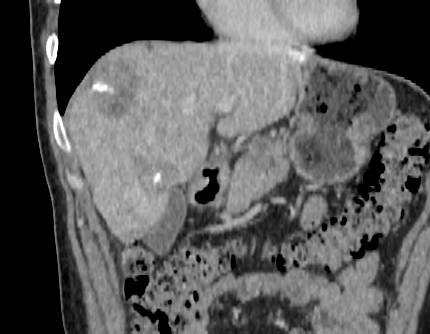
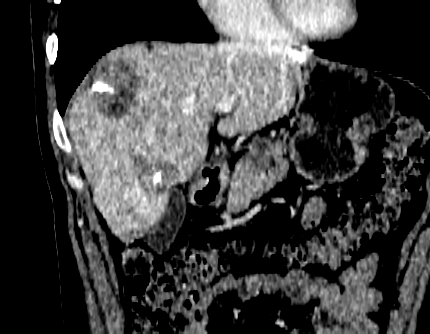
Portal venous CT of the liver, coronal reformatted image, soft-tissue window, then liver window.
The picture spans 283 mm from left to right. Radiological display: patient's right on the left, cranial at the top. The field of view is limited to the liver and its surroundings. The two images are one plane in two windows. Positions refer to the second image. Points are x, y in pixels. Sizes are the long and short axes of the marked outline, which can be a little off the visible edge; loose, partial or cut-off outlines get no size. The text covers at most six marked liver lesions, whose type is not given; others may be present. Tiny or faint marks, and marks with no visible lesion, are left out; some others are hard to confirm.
FINDINGS: This plane shows three marked liver lesions. (1) Heterogeneous mass, 40 by 33 mm, in the right lobe, at (115, 85). (2) Heterogeneous focal lesion, in the liver, at (156, 177). (3) 7 by 4 mm hypoattenuating lesion in the liver, abutting the liver capsule, at (148, 47). At this size, lesion 3 is too small to characterize. Lesion 1's attenuation is heterogeneous, from about 35 to 165 HU.
Conclusion: Three liver lesions on this plane.